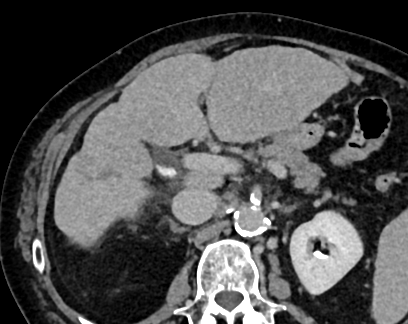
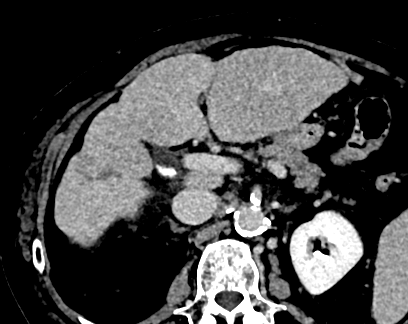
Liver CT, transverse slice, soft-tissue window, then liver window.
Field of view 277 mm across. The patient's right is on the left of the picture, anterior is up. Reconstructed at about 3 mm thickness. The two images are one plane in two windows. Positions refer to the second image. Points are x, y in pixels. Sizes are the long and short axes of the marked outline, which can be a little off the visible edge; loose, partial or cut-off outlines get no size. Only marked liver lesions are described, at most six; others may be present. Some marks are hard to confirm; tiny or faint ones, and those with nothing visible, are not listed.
- Findings: A faintly hypoattenuating focal lesion is seen in the right lobe.
- Appearance: Its attenuation is about 85 HU; the adjacent liver is about 95 HU.
- Position: It lies at (90, 168).
- Impression: Faintly hypoattenuating focal lesion in the right lobe.